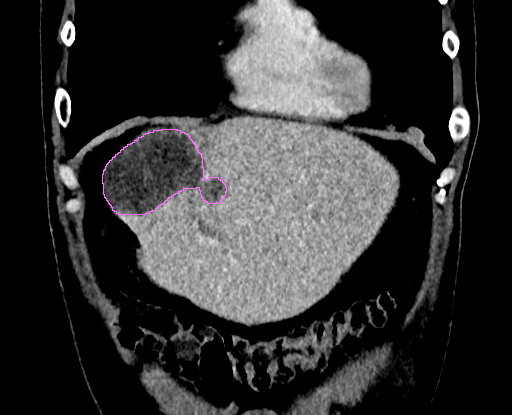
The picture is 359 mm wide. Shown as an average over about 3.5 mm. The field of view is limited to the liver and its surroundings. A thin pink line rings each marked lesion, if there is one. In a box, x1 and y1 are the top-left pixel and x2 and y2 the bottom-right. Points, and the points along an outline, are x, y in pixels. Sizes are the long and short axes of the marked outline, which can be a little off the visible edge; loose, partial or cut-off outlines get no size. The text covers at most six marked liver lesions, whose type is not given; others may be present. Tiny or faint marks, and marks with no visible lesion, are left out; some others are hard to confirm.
Portal venous liver CT, coronal reformat, liver window.
Findings: This plane shows a lobulated poorly enhancing, hypoattenuating mass lesion in the liver, abutting the liver capsule, about 8.7 x 5.8 cm overall. It is hypoattenuating to the liver parenchyma by about 55 HU (40 versus 95 HU). It may consist of adjoining lesions.
Conclusion: Lobulated poorly enhancing, hypoattenuating mass lesion, 8.7 cm, in the liver.